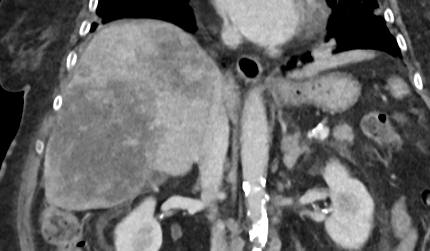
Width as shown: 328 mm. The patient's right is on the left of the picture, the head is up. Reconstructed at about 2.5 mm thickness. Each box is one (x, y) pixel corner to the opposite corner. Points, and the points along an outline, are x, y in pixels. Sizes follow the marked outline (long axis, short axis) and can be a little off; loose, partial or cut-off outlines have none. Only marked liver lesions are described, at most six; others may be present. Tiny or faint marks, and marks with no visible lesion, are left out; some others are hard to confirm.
Portal venous abdominal CT, coronal reconstruction, soft-tissue window, W 400 L 50.
This plane shows three marked areas that join into one lesion outside it. (1a) 111 x 83 mm hypoattenuating part in the right liver lobe, outline 111,77 144,81 149,85 153,92 153,124 163,127 163,136 150,155 150,167 145,178 132,195 111,204 87,201 69,206 62,197 54,195 56,184 48,159 50,129 72,85 102,83. (1b) 63 x 41 mm hypoattenuating part mostly in the right hepatic lobe, outline 161,28 174,29 183,39 196,43 201,53 212,64 213,70 210,72 211,86 206,94 202,96 191,96 171,90 158,82 151,62 152,58 158,52 156,42 152,37 152,32 155,29. (1c) Hypoattenuating part, 11 x 10 mm, in the right hepatic lobe, outline 82,64 90,68 91,71 89,75 80,76 77,73 78,67. Part 1a measures about 45 HU against about 105 HU in the liver around it. It is partially enhancing, ranging from about 25 to 80 HU.